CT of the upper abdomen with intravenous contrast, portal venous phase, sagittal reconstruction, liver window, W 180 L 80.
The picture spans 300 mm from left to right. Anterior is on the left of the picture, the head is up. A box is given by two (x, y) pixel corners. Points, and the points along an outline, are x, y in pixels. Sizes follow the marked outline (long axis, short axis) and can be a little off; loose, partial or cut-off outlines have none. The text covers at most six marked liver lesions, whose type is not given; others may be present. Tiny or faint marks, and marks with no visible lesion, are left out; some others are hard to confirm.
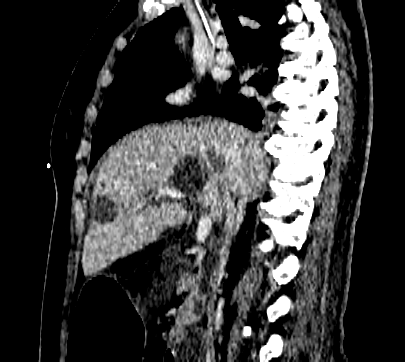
On this image: This plane shows at least two marked liver lesions. (1) Hypoattenuating mass lesion, 45 by 28 mm, in the liver, outline (207, 151) (216, 151) (217, 154) (222, 154) (224, 159) (224, 169) (222, 172) (220, 172) (219, 175) (210, 175) (202, 188) (196, 191) (195, 194) (184, 194) (183, 191) (177, 191) (176, 188) (171, 188) (169, 178) (178, 159) (182, 159) (183, 157) (205, 159). (2) Rounded hypoattenuating focal lesion, 24 by 22 mm, in the left lobe, outline (98, 195) (105, 195) (106, 197) (109, 197) (110, 200) (113, 200) (113, 202) (115, 203) (117, 208) (117, 215) (115, 216) (113, 221) (109, 221) (108, 223) (93, 223) (88, 218) (87, 205) (91, 202) (93, 197) (97, 197). Lesion 1's attenuation is about 30 HU; the adjacent liver is about 95 HU. It is partially enhancing, ranging from about 0 to 75 HU.
Conclusion: Multiple liver lesions, up to 4.5 cm here.